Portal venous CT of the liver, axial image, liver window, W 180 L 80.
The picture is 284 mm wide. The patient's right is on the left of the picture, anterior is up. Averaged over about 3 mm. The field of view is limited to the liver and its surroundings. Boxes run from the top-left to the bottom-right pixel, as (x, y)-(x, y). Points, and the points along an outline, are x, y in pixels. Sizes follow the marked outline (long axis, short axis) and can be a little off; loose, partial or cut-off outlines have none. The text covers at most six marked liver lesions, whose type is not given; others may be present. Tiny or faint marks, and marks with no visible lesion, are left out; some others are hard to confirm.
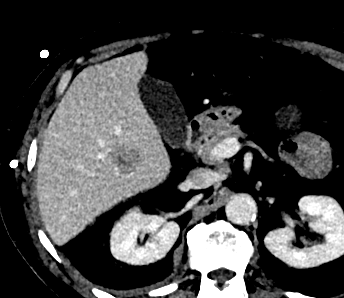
FINDINGS: There is a hypoattenuating focal lesion in the right lobe, measuring about 26 x 21 mm. Its attenuation is about 80 HU; the adjacent liver is about 105 HU. Its bounding box is (110, 147)-(140, 173).
Summary: Hypoattenuating focal lesion, 2.6 cm, in the right lobe.